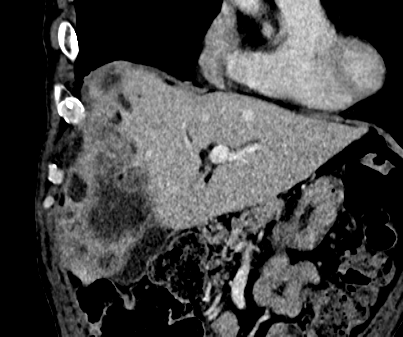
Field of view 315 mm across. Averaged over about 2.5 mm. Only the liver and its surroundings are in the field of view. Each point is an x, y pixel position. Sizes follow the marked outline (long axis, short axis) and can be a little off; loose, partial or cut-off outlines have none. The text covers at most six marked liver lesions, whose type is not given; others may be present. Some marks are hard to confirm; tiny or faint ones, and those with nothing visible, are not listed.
CT of the upper abdomen, portal venous phase, coronal reconstruction, liver window, W 150 L 80.
Description: One marked liver lesion appears as at least five separate parts on this plane. (1a) Large hypoattenuating, poorly enhancing part in the right hepatic lobe, at (119, 207). (1b) 20 by 18 mm poorly enhancing, hypoattenuating part in the right lobe, at (109, 79). (1c) Ovoid hypoattenuating part, 21 by 16 mm, in the right hepatic lobe, at (108, 261). (1d) Slightly hypoattenuating part in the right lobe, at (78, 249). (1e) 14 by 8 mm hypoattenuating part in the right liver lobe, at (126, 105). Part 1a is hypoattenuating to the liver parenchyma by about 40 HU (40 versus 80 HU). Its outline is notched, as when neighboring lesions touch.